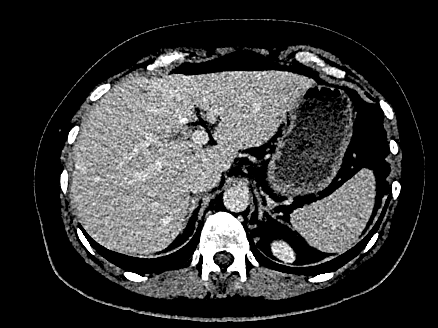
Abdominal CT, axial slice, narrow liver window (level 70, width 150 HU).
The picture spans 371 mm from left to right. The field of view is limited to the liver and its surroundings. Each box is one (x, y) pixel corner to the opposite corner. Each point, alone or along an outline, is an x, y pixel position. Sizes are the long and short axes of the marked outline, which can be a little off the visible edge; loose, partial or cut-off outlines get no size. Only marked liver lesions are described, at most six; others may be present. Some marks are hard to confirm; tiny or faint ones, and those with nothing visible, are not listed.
Hypoattenuating lesion in the liver, about 0.4 cm. It is too small to characterize. It lies within (141, 89) to (145, 92).